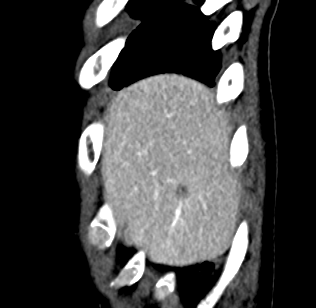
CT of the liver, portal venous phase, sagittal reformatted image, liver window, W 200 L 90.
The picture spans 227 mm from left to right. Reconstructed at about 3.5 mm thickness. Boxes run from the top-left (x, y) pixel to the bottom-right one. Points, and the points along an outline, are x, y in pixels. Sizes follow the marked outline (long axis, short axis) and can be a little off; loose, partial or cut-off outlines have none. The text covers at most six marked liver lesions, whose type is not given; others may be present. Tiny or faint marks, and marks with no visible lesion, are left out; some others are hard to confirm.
FINDINGS: This plane shows a hypoattenuating lesion in the right liver lobe, about 10 x 10 mm. Its attenuation is about 80 HU; the adjacent liver is about 120 HU. Its bounding box is (175, 184) to (187, 197).
Impression: Hypoattenuating lesion in the right liver lobe, 1.0 cm on this plane.